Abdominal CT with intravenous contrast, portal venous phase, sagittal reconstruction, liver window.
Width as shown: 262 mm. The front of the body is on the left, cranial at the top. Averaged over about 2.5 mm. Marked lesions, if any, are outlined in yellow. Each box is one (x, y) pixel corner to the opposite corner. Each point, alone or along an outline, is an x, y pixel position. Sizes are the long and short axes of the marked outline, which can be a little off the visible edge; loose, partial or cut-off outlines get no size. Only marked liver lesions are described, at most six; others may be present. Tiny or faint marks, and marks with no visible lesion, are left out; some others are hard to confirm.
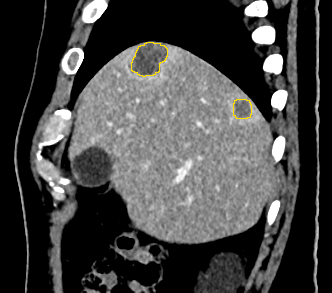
- Findings: This plane shows two marked liver lesions. (1) 3.2 x 2.4 cm oval poorly enhancing, hypoattenuating lesion in the right liver lobe, subcapsular, at (148, 57). (2) 1.6 x 1.5 cm round poorly enhancing, hypoattenuating focal lesion in the right liver lobe, toward the back, at (242, 109).
- Appearance: Lesion 1's attenuation is about 45 HU; the adjacent liver is about 100 HU. It is well defined.
- Impression: Multiple liver lesions in the right lobe, up to 3.2 cm here.